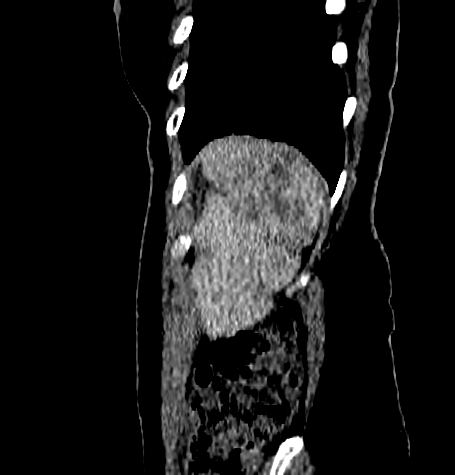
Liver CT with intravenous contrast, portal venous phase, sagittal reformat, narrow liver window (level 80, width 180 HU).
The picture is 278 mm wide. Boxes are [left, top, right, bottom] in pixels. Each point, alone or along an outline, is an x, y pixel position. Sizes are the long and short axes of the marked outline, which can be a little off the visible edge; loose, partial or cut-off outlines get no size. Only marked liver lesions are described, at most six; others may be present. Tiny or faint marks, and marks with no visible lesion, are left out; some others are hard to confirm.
This plane shows at least two marked areas that join into one lesion outside it. (1a) Hypoattenuating part, in the right lobe, at (277, 166). (1b) Hypoattenuating part, in the right liver lobe, at (288, 246). Part 1a measures about 60 HU against about 85 HU in the liver around it. It may consist of adjoining lesions.